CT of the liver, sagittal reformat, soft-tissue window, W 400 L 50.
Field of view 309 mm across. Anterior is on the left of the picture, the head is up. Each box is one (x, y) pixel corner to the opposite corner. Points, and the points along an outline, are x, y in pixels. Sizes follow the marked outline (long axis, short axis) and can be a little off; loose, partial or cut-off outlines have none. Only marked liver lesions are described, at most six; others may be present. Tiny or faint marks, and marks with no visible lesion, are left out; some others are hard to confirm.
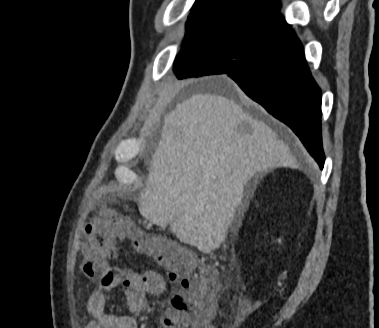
{"findings": "This plane shows a rounded hypoattenuating lesion in the liver, about 14 by 13 mm.", "appearance": "It is hypoattenuating to the liver parenchyma by about 35 HU (40 versus 75 HU).", "position": "It lies within (236, 120) to (252, 134).", "impression": "Rounded hypoattenuating lesion in the liver, 1.4 cm on this plane."}